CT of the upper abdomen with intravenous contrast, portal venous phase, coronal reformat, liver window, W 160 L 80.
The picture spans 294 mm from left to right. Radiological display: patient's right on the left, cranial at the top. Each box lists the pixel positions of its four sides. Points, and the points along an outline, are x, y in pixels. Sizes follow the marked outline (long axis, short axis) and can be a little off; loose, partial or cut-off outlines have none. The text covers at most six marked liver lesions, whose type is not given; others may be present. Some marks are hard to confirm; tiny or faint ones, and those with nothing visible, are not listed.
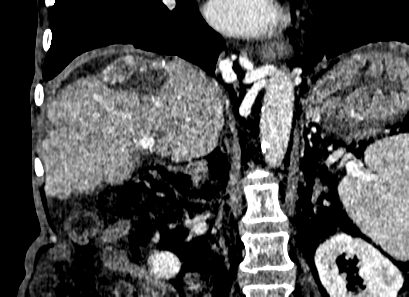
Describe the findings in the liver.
There is a hypoattenuating mass lesion in the right liver lobe.
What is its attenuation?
It measures about 55 HU against about 85 HU in the liver around it. It enhances only in part, measuring from about 30 to 95 HU.
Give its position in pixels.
Position: (143, 74).